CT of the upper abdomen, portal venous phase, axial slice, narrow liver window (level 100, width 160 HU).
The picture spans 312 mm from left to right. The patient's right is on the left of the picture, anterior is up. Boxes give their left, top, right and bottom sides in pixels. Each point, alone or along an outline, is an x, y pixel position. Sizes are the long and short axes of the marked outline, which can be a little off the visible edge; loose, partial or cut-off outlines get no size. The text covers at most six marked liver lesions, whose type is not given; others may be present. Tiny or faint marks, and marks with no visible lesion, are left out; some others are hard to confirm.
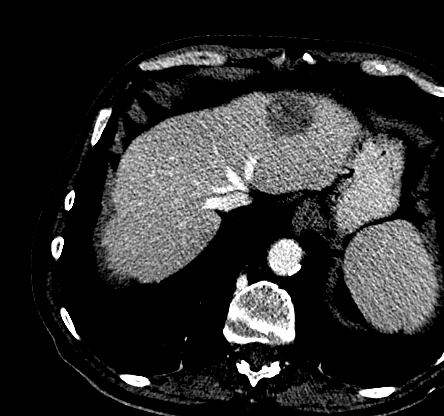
Hypoattenuating mass lesion in the left liver lobe, about 36 x 32 mm. It measures about 70 HU against about 110 HU in the liver around it. Location on the image: left=266, top=92, right=314, bottom=136.